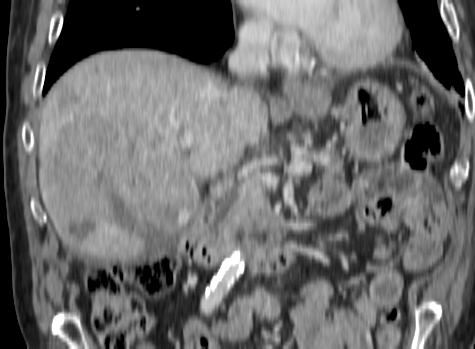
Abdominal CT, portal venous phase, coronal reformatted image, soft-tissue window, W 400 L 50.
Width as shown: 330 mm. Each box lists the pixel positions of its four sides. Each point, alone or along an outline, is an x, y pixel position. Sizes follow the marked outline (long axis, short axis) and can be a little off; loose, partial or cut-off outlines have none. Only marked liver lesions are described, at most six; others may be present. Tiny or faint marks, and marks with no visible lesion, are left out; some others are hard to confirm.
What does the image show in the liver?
At least two marked liver lesions are seen on this plane. (1) Large hypoattenuating lesion, in the right hepatic lobe, at (116, 195). (2) 17 x 15 mm rounded hypoattenuating focal lesion in the right hepatic lobe, outline (62, 86) (73, 86) (73, 89) (78, 93) (78, 100) (75, 104) (75, 107) (60, 107) (58, 97).
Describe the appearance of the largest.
Lesion 1 is hypoattenuating to the liver parenchyma by about 25 HU (80 versus 105 HU). It enhances only in part, measuring from about 35 to 105 HU.